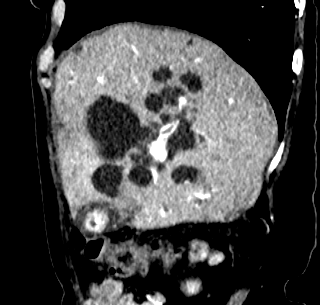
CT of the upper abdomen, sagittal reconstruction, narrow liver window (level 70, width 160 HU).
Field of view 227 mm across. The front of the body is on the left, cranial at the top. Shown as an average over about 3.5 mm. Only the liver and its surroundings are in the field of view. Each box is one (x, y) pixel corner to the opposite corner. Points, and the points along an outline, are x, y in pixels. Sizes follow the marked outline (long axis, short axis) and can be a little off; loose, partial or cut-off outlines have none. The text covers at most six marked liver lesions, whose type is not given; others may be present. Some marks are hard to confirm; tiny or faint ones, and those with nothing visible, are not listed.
Description: There are at least five marked areas on this plane; they are parts of at least four liver lesions. (1a) Hypoattenuating part in the right liver lobe, 73 by 44 mm overall, outline 100,96 128,104 144,127 154,129 139,150 163,166 153,172 148,185 138,186 130,178 130,158 120,159 117,164 122,167 122,179 114,197 99,192 92,182 93,173 104,160 88,131 86,111. (1b) Large hypoattenuating part in the right hepatic lobe, at (166, 102). (2) Hypoattenuating focal lesion, 21 by 14 mm, in the right lobe, outline 182,165 192,166 199,170 200,179 194,183 176,183 173,179 172,172 176,167. (3) 7 by 5 mm hypoattenuating lesion in the liver, subcapsular, outline 76,45 80,45 81,50 77,52 73,51 73,48. (4) 3 mm hypoattenuating lesion in the right liver lobe, outline 188,41 191,41 191,43 188,43. Lesions 3 and 4 are too small to characterize. Part 1a is hypoattenuating to the liver parenchyma by about 85 HU (15 versus 100 HU). It may consist of adjoining lesions. It is well circumscribed.
Conclusion: Multiple liver lesions. All are hypoattenuating to the liver.